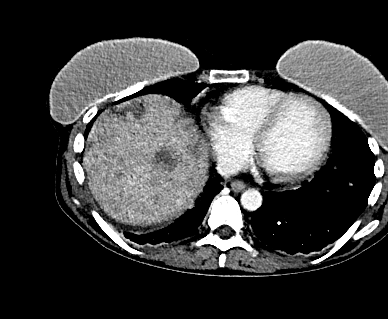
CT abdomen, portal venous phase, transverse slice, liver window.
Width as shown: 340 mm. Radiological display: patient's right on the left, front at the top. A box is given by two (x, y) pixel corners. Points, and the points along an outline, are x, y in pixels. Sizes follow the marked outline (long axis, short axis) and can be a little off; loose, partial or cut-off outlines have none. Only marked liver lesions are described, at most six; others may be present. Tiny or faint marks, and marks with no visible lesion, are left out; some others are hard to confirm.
FINDINGS: Two marked liver lesions are seen on this slice. (1) Hypoattenuating, poorly enhancing focal lesion, mainly in the right lobe, at (167, 159). (2) Hypoattenuating, poorly enhancing lesion, in the right hepatic lobe, at (137, 109). Lesion 1 is hypoattenuating to the liver parenchyma by about 30 HU (55 versus 85 HU).
Conclusion: Multiple liver lesions in the right lobe.